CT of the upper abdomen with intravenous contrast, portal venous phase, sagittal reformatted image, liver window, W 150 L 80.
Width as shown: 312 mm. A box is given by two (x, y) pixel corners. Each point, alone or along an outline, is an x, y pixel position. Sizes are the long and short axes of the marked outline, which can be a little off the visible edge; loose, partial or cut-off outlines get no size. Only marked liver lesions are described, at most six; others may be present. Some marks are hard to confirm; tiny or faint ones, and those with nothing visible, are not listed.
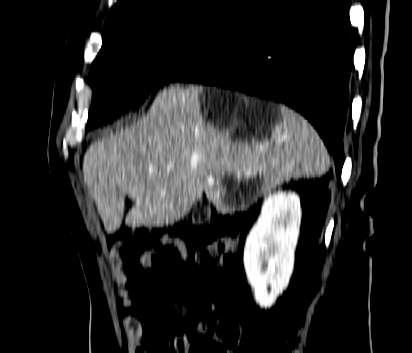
- Findings: One marked liver lesion appears as two separate parts on this plane. (1a) 66 x 37 mm hypoattenuating part in the right lobe, within (198, 86)-(281, 144). (1b) 35 x 30 mm round poorly enhancing, hypoattenuating part in the right hepatic lobe, within (219, 175)-(263, 207).
- Appearance: Part 1a is hypoattenuating to the liver parenchyma by about 60 HU (30 versus 90 HU).